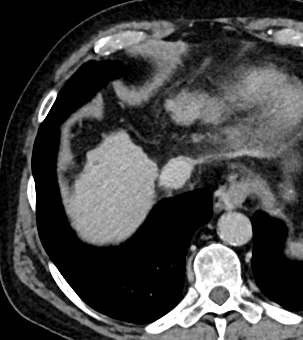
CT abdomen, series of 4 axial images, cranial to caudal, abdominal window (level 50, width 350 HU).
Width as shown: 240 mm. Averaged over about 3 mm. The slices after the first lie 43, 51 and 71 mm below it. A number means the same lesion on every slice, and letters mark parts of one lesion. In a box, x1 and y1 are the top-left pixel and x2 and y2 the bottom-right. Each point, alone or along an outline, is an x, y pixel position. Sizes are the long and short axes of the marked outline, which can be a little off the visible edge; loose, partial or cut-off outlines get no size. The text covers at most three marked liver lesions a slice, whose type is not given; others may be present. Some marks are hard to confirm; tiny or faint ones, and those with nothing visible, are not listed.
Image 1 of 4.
(1) There is a hypoattenuating lesion in the right liver lobe, measuring about 0.4 cm. It is too small to characterize. Its bounding box is x1=94 y1=161 x2=98 y2=164.
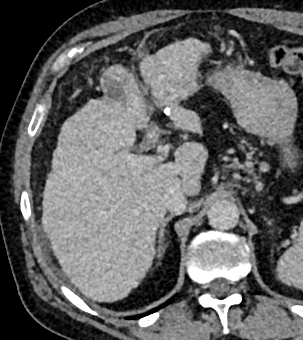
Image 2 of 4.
(2) Hypoattenuating lesion in the liver, subcapsular, about 3.1 x 2.1 cm. Its attenuation is about 55 HU; the adjacent liver is about 100 HU. It is heterogeneous, ranging from about 20 to 105 HU. It lies within x1=104 y1=66 x2=129 y2=104.
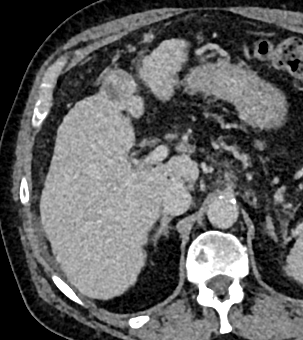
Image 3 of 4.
(2) There is a rounded hypoattenuating lesion in the liver, abutting the liver capsule, measuring about 2.4 x 2.0 cm. It measures about 75 HU against about 100 HU in the liver around it. It is heterogeneous, ranging from about 30 to 110 HU. Its bounding box is x1=106 y1=70 x2=130 y2=98.
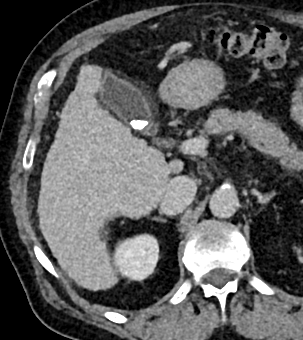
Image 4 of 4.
No focal liver lesion is marked on this slice. The liver measures about 100 HU.
Conclusion: Two marked liver lesions are seen on these slices. The largest spans 27 mm transverse, 31 mm anteroposterior and 27 mm craniocaudal, volume about 9.4 mL.